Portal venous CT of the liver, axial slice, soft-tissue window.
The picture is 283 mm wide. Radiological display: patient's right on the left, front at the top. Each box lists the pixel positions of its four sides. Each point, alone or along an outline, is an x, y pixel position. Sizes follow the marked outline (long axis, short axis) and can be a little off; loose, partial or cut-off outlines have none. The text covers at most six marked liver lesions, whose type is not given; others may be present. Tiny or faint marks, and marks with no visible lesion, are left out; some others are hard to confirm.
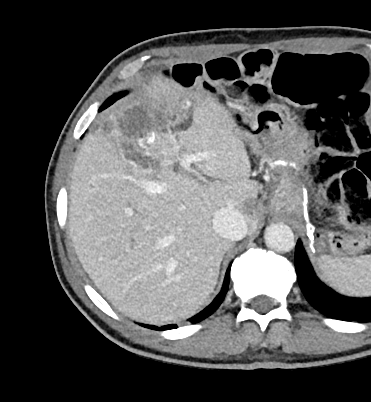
{"findings": "Two marked liver lesions are seen on this slice. (1) Large lobulated hypoattenuating mass, mostly in the right hepatic lobe, at (141, 133). (2) 8 mm hypoattenuating lesion in the liver, within left=245, top=201, right=254, bottom=210.", "appearance": "Lesion 1 is hypoattenuating to the liver parenchyma by about 45 HU (70 versus 115 HU). It enhances only in part, measuring from about 35 to 135 HU. Its outline is notched, as when neighboring lesions touch.", "impression": "Multiple liver lesions."}